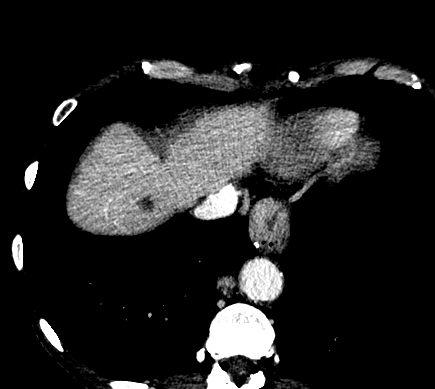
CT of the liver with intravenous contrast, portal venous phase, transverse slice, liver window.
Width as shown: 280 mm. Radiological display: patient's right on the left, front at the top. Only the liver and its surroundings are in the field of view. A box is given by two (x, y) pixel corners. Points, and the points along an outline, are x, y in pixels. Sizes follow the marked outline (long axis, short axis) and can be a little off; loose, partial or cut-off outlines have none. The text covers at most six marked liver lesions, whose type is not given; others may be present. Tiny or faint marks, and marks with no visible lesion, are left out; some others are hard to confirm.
Description: This slice shows a hypoattenuating, poorly enhancing focal lesion in the liver. It is larger on the slices below. Its attenuation is about 55 HU; the adjacent liver is about 110 HU. Its margin is well defined. Location on the image: (146, 203).
Conclusion: Hypoattenuating, poorly enhancing focal lesion in the liver on this slice.